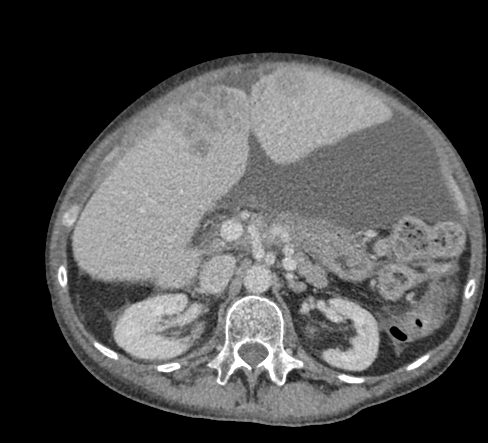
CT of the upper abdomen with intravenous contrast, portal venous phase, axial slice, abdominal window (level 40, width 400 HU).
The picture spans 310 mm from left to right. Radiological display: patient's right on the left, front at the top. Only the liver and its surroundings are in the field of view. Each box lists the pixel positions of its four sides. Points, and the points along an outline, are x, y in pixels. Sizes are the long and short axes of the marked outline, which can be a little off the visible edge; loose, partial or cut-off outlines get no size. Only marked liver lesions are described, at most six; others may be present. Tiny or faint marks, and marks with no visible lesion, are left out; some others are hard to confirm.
Description: This slice shows two marked liver lesions. (1) Hypoattenuating mass lesion, 46 by 34 mm, mostly in the left hepatic lobe, within left=174, top=87, right=242, bottom=156. (2) 21 by 16 mm oval hypoattenuating lesion in the left liver lobe, within left=273, top=71, right=304, bottom=96. Lesion 1 is hypoattenuating to the liver parenchyma by about 25 HU (75 versus 100 HU).
Impression: Two liver lesions in the left lobe, the largest 4.6 cm on this slice.